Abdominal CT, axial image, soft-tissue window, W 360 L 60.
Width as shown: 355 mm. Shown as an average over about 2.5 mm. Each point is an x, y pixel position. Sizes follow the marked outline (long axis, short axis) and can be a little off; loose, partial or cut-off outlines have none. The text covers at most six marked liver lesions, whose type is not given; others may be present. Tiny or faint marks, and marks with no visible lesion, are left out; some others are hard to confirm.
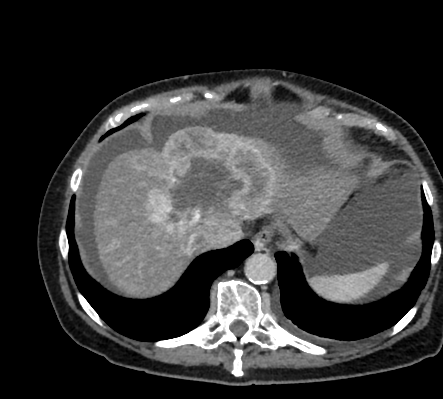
- Findings: This slice shows two marked areas that join into one lesion outside it. (1a) Large heterogeneous part mostly in the left hepatic lobe, at (223, 178). (1b) Hypoattenuating part in the liver, at (200, 242).
- Appearance: Part 1a is heterogeneous, ranging from about 15 to 125 HU.